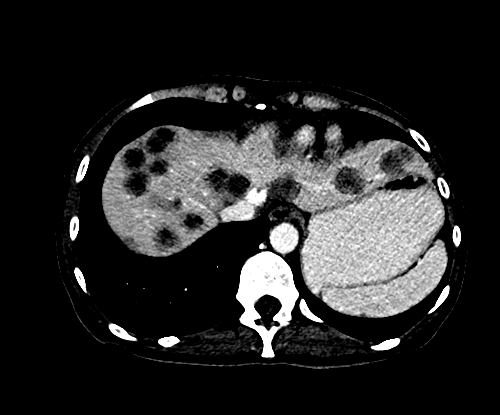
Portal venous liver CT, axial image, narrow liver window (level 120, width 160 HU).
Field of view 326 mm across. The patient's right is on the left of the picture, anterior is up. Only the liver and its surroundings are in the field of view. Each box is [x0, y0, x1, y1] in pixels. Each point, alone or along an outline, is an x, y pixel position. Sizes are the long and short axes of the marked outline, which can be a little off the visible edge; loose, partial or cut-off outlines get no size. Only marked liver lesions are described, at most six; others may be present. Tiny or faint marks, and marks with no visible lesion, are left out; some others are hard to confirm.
Findings: This slice shows at least nine marked areas, which belong to at least eight liver lesions. (1) 5.0 x 3.0 cm hypoattenuating lesion mainly in the right lobe, subcapsular, within [121, 127, 174, 195]. (2) Ovoid hypoattenuating lesion, 2.9 x 2.1 cm, in the liver, within [206, 168, 249, 204]. (3) Oval hypoattenuating focal lesion, 2.4 x 1.6 cm, in the left hepatic lobe, subcapsular, within [379, 147, 414, 176]. (4) 2.2 x 1.9 cm rounded hypoattenuating lesion in the liver, within [334, 167, 365, 196]. (5) Round hypoattenuating focal lesion, 1.7 x 1.5 cm, in the right lobe, within [154, 227, 179, 250]. (6a) Hypoattenuating part, 1.4 x 1.2 cm, in the right liver lobe, within [182, 213, 202, 230]. Lesion 1 measures about 50 HU against about 130 HU in the liver around it. It enhances only in part.
Summary: Multiple liver lesions in both lobes, up to 5.0 cm here. All are hypoattenuating to the liver.